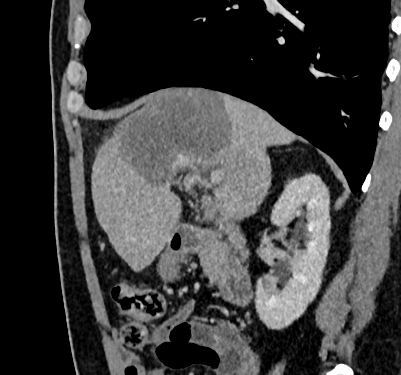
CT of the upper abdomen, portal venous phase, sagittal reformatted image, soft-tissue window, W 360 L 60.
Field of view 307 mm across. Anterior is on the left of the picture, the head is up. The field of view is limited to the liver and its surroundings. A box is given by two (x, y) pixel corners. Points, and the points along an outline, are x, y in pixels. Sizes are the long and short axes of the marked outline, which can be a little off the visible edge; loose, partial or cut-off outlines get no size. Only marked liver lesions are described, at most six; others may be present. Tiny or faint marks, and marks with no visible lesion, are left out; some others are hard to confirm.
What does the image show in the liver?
A hypoattenuating, poorly enhancing mass is seen in the liver, subcapsular; it measures about 8.9 x 5.8 cm on this plane.
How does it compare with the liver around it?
Its attenuation is about 40 HU; the adjacent liver is about 85 HU.
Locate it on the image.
Its edge follows (195, 89) (213, 91) (222, 99) (223, 109) (231, 124) (228, 143) (220, 151) (210, 157) (196, 157) (188, 153) (178, 153) (173, 162) (172, 174) (166, 182) (162, 184) (148, 182) (122, 157) (120, 149) (121, 128) (132, 116) (142, 111) (159, 95) (172, 93) (173, 91).